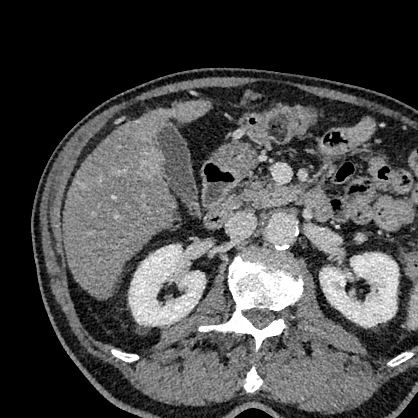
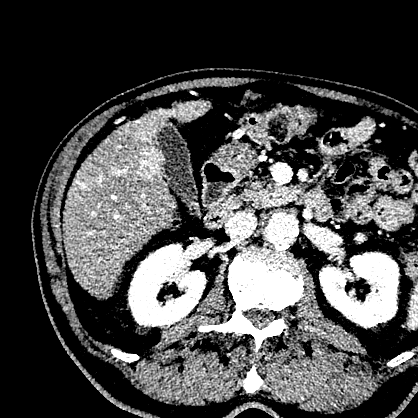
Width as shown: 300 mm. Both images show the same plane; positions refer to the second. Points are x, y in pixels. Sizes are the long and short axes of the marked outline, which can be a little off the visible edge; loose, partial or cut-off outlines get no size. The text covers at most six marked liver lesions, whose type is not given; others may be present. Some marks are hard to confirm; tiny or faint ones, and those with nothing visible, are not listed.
Abdominal CT, axial image, soft-tissue window, then liver window.
This slice shows a hyperattenuating focal lesion in the right lobe. It measures about 90 HU against about 60 HU in the liver around it. It lies at (148, 165).